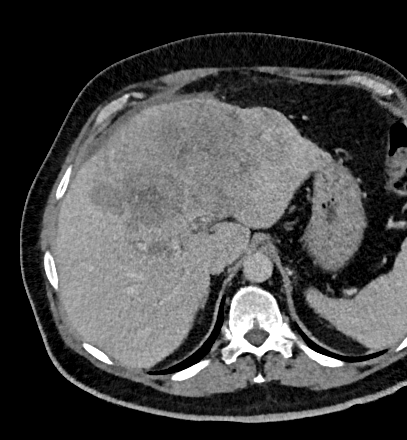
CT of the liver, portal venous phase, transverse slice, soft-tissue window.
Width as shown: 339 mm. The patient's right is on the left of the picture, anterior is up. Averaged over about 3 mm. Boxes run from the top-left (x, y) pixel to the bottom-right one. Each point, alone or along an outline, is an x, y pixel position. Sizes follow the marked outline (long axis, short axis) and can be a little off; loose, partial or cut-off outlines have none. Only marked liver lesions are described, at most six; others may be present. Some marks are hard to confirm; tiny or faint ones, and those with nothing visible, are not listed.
There is a large hypoattenuating mass lesion in the liver. It is hypoattenuating to the liver parenchyma by about 25 HU (70 versus 95 HU). Location on the image: (182, 159).